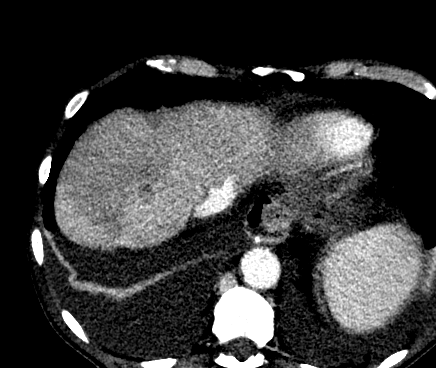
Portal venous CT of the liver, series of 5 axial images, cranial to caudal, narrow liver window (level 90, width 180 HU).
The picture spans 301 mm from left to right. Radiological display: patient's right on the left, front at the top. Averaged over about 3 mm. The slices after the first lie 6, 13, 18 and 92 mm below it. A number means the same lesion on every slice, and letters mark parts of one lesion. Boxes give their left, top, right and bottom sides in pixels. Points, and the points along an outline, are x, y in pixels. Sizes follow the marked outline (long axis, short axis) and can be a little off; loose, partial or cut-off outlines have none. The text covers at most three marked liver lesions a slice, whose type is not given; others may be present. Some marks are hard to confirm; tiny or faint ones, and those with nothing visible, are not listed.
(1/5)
(1) Large lobulated mildly hypoattenuating mass mostly in the right hepatic lobe. It measures about 85 HU against about 100 HU in the liver around it. Its outline is notched, as when neighboring lesions touch. Location on the image: (108, 178).
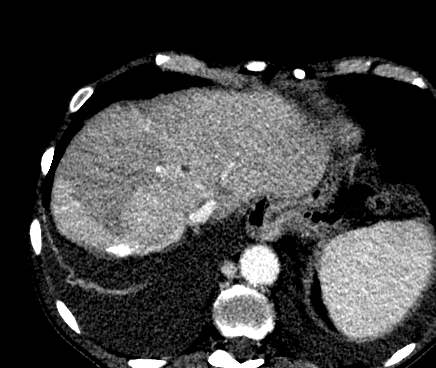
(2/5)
This slice shows two marked liver lesions. (1) Large lobulated mildly hypoattenuating lesion, mainly in the right lobe, at (103, 174). (2) Hypoattenuating lesion, 4 mm, in the liver, within left=182, top=166, right=187, bottom=170. At this size, lesion 2 is too small to characterize. Lesion 1 is hypoattenuating to the liver parenchyma by about 15 HU (90 versus 105 HU). Its outline is notched, as when neighboring lesions touch.
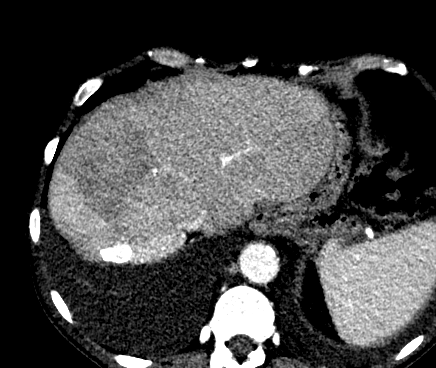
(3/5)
Two marked liver lesions are seen on this slice. (1) Large lobulated mildly hypoattenuating mass lesion, mainly in the right lobe, at (105, 179). (3) Hyperattenuating lesion, 17 x 8 mm, in the right hepatic lobe, within left=104, top=247, right=127, bottom=260. Lesion 1's attenuation is about 85 HU; the adjacent liver is about 100 HU. It may consist of adjoining lesions.
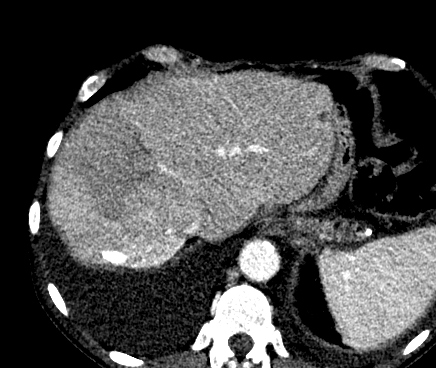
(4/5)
Three focal liver lesions are marked on this slice. (1) Slightly hypoattenuating mass, mainly in the right lobe, at (108, 176). (4) Hypoattenuating lesion, 8 mm, in the left hepatic lobe, within left=318, top=112, right=326, bottom=121. (3) Hyperattenuating lesion, in the right lobe, at (111, 256). It is larger on the slices above. At this size, lesion 4 is too small to characterize. Lesion 1 is hypoattenuating to the liver parenchyma by about 15 HU (85 versus 100 HU).
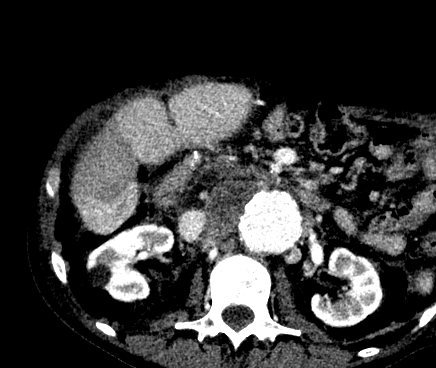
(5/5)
(1) This slice shows a hypoattenuating lesion in the right liver lobe, about 47 x 39 mm. Its attenuation is about 90 HU; the adjacent liver is about 110 HU. Its bounding box is left=76, top=133, right=132, bottom=201.
Summary: The scan holds four marked liver lesions in both lobes.